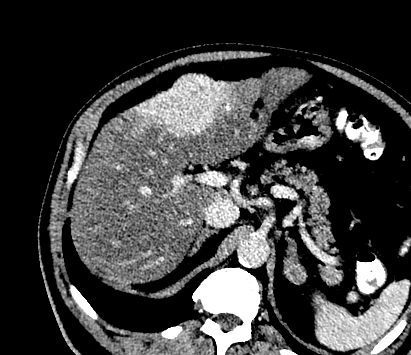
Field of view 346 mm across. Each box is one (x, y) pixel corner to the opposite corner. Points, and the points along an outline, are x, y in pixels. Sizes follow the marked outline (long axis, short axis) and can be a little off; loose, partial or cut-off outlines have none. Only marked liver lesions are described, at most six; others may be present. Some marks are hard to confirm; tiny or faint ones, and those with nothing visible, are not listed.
Abdominal CT, axial image, liver window.
Mass in the left hepatic lobe, abutting the liver capsule. Location on the image: (194, 101).